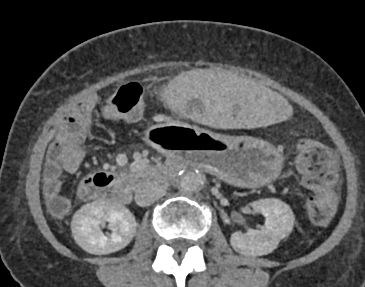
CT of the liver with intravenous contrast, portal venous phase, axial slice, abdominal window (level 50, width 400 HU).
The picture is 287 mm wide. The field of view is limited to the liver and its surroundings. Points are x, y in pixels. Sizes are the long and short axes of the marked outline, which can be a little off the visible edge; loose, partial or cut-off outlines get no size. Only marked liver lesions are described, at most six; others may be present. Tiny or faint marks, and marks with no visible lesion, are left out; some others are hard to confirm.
This slice shows two marked liver lesions. (1) Round poorly enhancing, hypoattenuating lesion, 1.5 x 1.3 cm, in the liver, at (195, 106). (2) 0.8 x 0.6 cm hypoattenuating lesion in the liver, at (236, 108). Lesion 1 measures about 45 HU against about 85 HU in the liver around it.